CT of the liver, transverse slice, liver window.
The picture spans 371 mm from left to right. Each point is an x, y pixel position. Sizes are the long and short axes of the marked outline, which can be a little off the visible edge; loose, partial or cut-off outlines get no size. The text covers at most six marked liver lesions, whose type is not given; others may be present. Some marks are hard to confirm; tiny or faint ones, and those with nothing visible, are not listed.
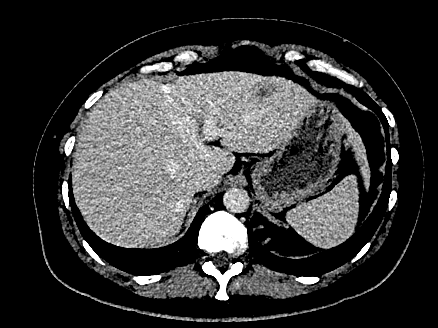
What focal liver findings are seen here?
There is an ovoid hypoattenuating focal lesion in the left liver lobe, measuring about 1.7 x 1.1 cm.
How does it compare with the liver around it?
Its attenuation is about 60 HU; the adjacent liver is about 90 HU.